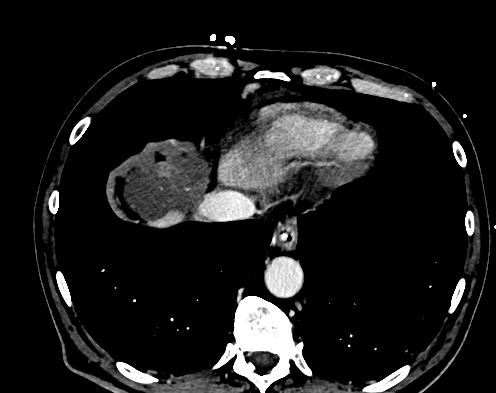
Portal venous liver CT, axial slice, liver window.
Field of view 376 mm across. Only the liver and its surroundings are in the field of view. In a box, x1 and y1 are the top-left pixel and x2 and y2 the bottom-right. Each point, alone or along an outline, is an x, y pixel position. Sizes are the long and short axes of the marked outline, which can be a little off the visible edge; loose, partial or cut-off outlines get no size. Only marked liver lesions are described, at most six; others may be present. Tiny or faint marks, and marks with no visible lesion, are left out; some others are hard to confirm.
FINDINGS: There is a poorly enhancing, hypoattenuating lesion in the liver. It measures about 50 HU against about 100 HU in the liver around it. Location on the image: (162, 190).
Summary: Poorly enhancing, hypoattenuating lesion in the liver.